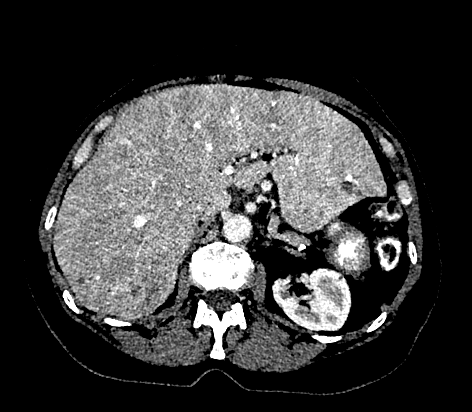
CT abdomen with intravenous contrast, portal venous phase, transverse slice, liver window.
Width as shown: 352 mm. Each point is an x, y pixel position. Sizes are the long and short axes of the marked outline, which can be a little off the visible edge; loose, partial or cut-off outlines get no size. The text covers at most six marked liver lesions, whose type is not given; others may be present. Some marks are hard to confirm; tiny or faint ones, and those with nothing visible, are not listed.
There are six marked areas on this slice; they are parts of five liver lesions. (1a) Mildly hypoattenuating part mainly in the right lobe, at (151, 286). (2) Ovoid slightly hypoattenuating lesion, 22 x 17 mm, in the left lobe, at (187, 101). (1b) Faintly hypoattenuating part, in the right lobe, posteriorly, at (121, 267). (3) Hypoattenuating lesion, in the right liver lobe, anteriorly, at (121, 152). (4) 10 x 9 mm rounded hypoattenuating, poorly enhancing lesion in the left hepatic lobe, at (348, 187). (5) Hypoattenuating lesion, 4 mm, in the right hepatic lobe, posteriorly, at (80, 280). At this size, lesion 5 is too small to characterize. Part 1a is hypoattenuating to the liver parenchyma by about 10 HU (85 versus 95 HU).